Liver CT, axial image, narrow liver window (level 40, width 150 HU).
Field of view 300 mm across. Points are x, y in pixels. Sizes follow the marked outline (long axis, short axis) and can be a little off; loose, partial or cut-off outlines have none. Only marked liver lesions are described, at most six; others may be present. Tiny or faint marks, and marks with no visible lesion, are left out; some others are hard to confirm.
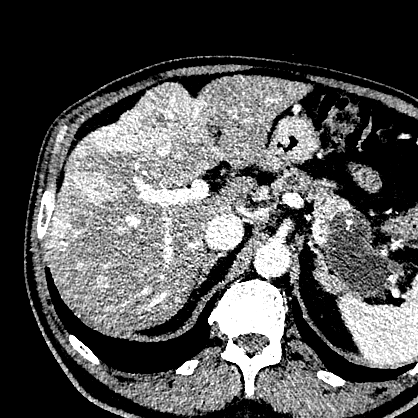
This slice shows a mildly hypoattenuating lesion in the right lobe, about 10 by 8 mm. It is hypoattenuating to the liver parenchyma by about 15 HU (50 versus 65 HU). Position: (78, 221).